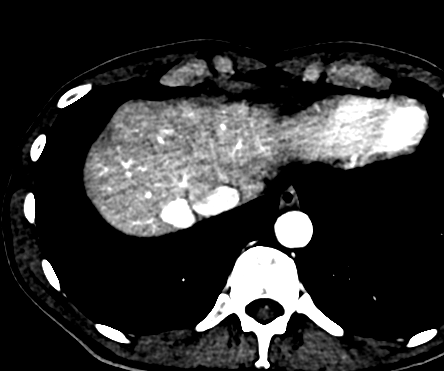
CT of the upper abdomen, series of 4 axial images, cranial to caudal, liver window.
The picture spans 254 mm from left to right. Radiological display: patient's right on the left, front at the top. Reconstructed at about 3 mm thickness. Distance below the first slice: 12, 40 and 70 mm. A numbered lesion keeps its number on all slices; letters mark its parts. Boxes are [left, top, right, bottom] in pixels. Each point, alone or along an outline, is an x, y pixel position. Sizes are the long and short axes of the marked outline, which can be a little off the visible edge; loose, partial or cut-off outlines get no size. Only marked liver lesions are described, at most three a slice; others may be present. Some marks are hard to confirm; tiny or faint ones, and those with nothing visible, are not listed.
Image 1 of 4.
(1) This slice shows a markedly hyperattenuating lesion mainly in the right lobe, abutting the liver capsule, about 21 x 16 mm. Location on the image: [160, 199, 194, 228].
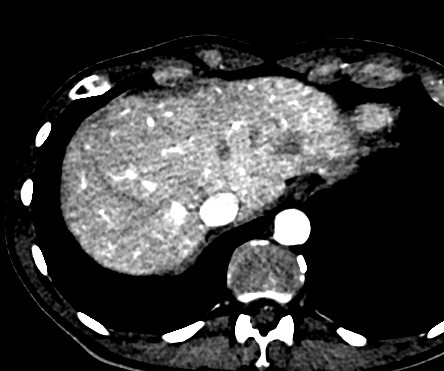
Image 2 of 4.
(1) Ovoid markedly hyperattenuating focal lesion in the right hepatic lobe. It is larger on the slices above. Position: (176, 212).
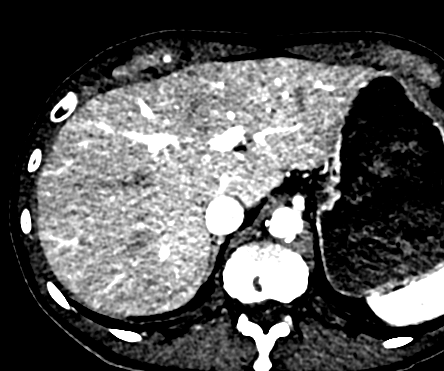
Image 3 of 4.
No marked lesion here. The liver measures about 145 HU.
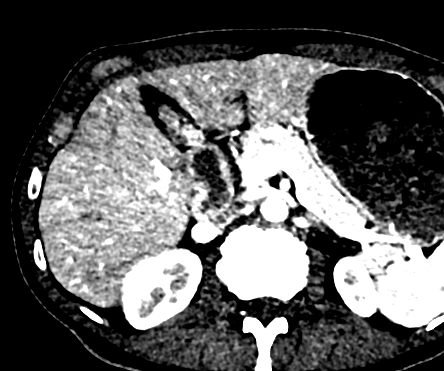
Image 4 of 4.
No focal liver lesion is marked on this slice. The liver measures about 145 HU.
Conclusion: One liver lesion is marked in the scan in the right lobe. It has a longest axial diameter of 23 mm over all slices, spans 20 mm from top to bottom and holds about 4.3 mL.